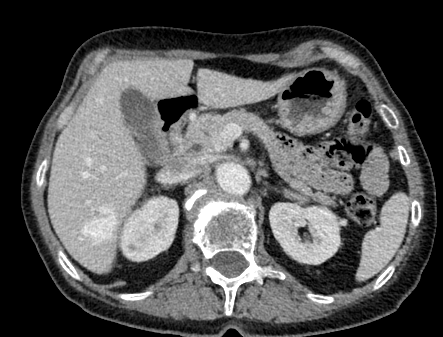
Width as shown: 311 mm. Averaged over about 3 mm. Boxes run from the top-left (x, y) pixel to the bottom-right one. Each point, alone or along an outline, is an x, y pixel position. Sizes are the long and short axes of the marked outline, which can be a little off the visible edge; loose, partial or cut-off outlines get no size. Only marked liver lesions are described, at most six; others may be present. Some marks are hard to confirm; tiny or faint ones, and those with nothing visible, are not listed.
Portal venous abdominal CT, transverse slice, soft-tissue window.
- Findings: Ovoid hyperattenuating focal lesion in the right hepatic lobe, toward the back, about 26 x 19 mm.
- Appearance: Its attenuation is about 165 HU; the adjacent liver is about 115 HU.
- Position: 101,208 109,208 115,217 115,232 109,239 96,239 83,233 83,226 87,222 97,219 98,211.
- Impression: Ovoid hyperattenuating focal lesion in the right hepatic lobe, up to 2.6 cm here.